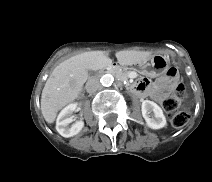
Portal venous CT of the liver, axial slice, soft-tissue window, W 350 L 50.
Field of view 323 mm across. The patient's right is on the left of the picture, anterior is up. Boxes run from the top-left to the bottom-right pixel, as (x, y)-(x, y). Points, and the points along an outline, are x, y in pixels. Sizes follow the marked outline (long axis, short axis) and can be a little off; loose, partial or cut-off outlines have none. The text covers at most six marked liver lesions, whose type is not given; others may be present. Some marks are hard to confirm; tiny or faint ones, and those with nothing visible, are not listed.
FINDINGS: Round hypoattenuating lesion in the right hepatic lobe, about 1.5 x 1.2 cm. Its attenuation is about 95 HU; the adjacent liver is about 115 HU. Position: (69, 78)-(76, 87).
Summary: Round hypoattenuating lesion in the right hepatic lobe, 1.5 cm on this slice.